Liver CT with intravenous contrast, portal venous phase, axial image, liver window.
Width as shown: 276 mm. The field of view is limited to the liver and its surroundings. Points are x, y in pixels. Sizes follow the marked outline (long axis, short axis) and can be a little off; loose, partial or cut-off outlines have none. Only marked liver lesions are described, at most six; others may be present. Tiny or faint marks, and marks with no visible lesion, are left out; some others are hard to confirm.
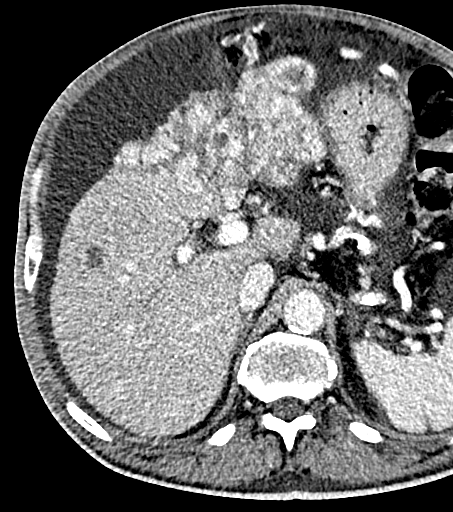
On this image: Two marked liver lesions are seen on this slice. (1) Large lobulated heterogeneously enhancing mass, mainly in the left lobe, at (272, 124). (2) Hypoattenuating focal lesion, 1.4 x 1.3 cm, in the right lobe, at (96, 256). Lesion 1 ranges from about 45 to 110 HU. It could be a cluster of lesions or two adjacent lesions that have merged.
Conclusion: Multiple liver lesions in both lobes.